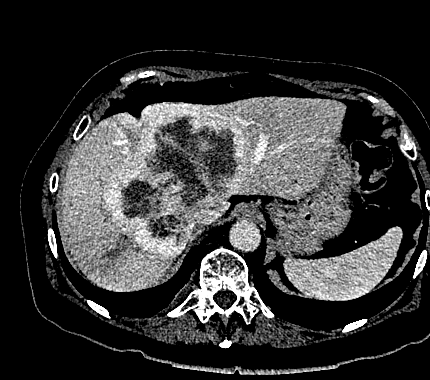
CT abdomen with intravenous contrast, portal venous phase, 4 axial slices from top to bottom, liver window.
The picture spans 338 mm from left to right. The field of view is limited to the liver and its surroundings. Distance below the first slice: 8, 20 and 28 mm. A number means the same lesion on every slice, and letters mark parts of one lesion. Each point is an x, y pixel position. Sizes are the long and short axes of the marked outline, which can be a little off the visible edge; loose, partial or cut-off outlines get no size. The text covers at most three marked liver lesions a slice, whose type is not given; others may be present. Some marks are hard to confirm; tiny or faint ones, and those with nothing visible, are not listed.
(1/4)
(1) Large heterogeneously enhancing mass in the liver. It is partially enhancing, ranging from about 20 to 150 HU. Position: (188, 155).
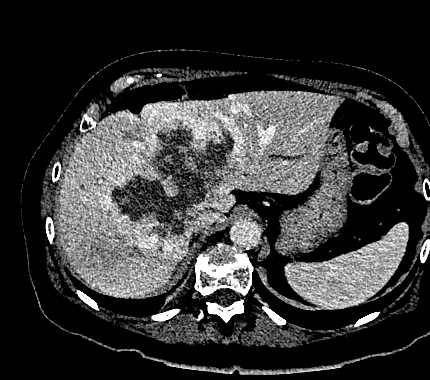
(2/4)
(1) There is a large lobulated hypoattenuating lesion in the liver. Its attenuation is about 60 HU; the adjacent liver is about 110 HU. It enhances only in part, measuring from about 20 to 140 HU. Location on the image: (156, 212).
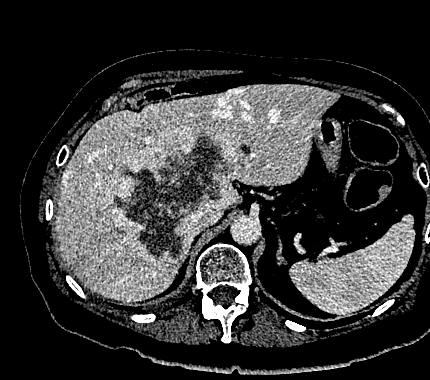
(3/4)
(1) Large hypoattenuating mass lesion in the liver. Its attenuation is about 50 HU; the adjacent liver is about 115 HU. It enhances only in part, measuring from about 15 to 125 HU. It lies at (162, 195).
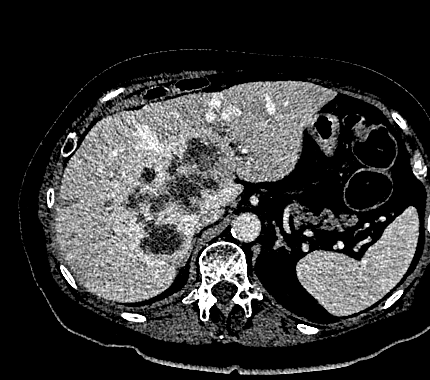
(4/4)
Two focal liver lesions are marked on this slice. (1) Large hypoattenuating mass lesion in the liver, at (165, 213). (2) Hypoattenuating lesion, in the right lobe, at (67, 202). It is larger on the slices below. Lesion 1 measures about 65 HU against about 115 HU in the liver around it. It is partially enhancing, ranging from about 20 to 135 HU.
Conclusion: Two marked liver lesions are seen on these slices in both lobes.